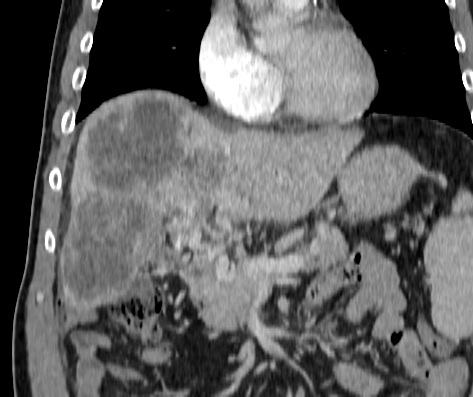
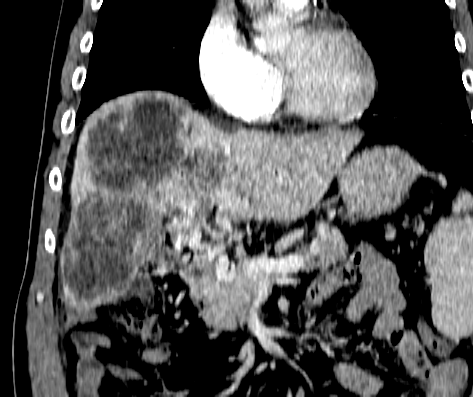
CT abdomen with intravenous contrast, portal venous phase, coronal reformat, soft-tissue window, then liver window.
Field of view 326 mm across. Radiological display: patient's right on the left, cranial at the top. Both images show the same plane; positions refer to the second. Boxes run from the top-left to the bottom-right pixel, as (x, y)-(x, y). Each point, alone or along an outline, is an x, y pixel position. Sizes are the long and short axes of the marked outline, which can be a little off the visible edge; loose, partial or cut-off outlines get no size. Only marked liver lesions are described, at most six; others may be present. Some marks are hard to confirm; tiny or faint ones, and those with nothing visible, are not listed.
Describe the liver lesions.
A large hypoattenuating mass lesion is seen mostly in the right hepatic lobe.
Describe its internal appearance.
Its attenuation is about 35 HU; the adjacent liver is about 85 HU. It is partially enhancing, ranging from about 10 to 65 HU. It could be a cluster of lesions or two adjacent lesions that have merged.
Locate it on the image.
Location on the image: (112, 234).